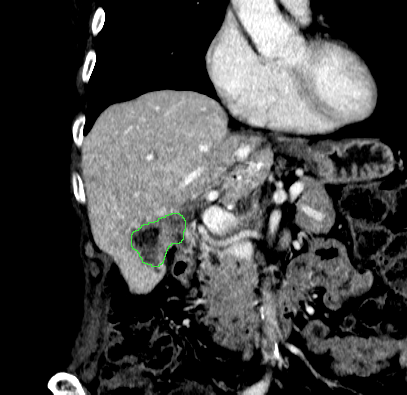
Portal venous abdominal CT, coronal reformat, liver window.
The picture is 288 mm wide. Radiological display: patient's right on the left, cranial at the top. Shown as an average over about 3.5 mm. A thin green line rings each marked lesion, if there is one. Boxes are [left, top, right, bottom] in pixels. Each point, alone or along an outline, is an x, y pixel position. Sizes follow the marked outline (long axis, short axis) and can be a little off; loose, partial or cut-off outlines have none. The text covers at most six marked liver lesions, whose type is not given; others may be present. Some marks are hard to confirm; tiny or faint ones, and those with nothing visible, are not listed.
{"findings": "Hypoattenuating lesion in the right hepatic lobe, about 4.2 x 2.8 cm.", "appearance": "It is hypoattenuating to the liver parenchyma by about 55 HU (75 versus 130 HU). It is partially enhancing, ranging from about 35 to 115 HU.", "impression": "Hypoattenuating lesion, 4.2 cm, in the right hepatic lobe."}